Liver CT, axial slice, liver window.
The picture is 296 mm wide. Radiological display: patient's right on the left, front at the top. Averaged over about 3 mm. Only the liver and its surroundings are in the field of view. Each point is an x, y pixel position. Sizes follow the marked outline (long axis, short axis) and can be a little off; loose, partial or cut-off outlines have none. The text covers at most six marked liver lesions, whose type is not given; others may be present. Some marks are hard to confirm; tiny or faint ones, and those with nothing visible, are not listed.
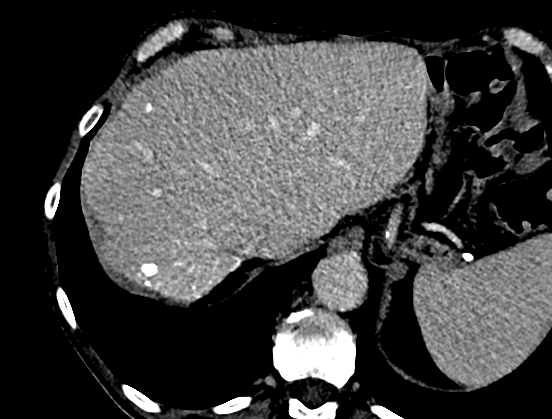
- Findings: Round markedly hyperattenuating focal lesion in the right hepatic lobe. This slice passes near its lower end.
- Appearance: A markedly hyperattenuating focus of over 300 HU lies within it.
- Position: (149, 268).
- Impression: Round markedly hyperattenuating focal lesion in the right hepatic lobe on this slice.